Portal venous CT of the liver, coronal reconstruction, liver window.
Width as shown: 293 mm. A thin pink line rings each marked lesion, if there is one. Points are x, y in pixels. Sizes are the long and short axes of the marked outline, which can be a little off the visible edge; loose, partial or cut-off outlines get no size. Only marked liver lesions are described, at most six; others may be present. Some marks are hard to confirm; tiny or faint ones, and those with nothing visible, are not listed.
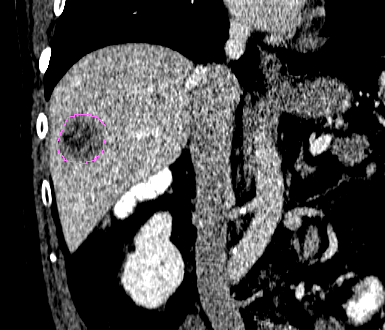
Description: A round hypoattenuating mass lesion is seen in the right hepatic lobe; it measures about 40 x 35 mm on this plane. It measures about 60 HU against about 110 HU in the liver around it. It enhances only in part, measuring from about 20 to 95 HU.
Impression: Round hypoattenuating mass lesion, 4.0 cm, in the right hepatic lobe.